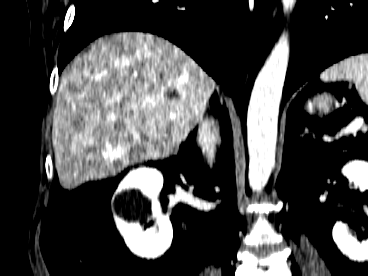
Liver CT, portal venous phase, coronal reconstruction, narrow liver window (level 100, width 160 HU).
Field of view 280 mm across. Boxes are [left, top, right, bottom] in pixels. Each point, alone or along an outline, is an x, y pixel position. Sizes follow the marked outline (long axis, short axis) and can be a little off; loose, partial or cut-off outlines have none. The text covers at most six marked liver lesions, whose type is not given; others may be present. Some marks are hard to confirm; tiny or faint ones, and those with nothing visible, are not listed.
- Findings: Hypoattenuating focal lesion in the right lobe, about 1.3 x 1.1 cm.
- Appearance: It is hypoattenuating to the liver parenchyma by about 65 HU (75 versus 140 HU). It is well circumscribed.
- Position: Its bounding box is [164, 87, 179, 99].
- Impression: Hypoattenuating focal lesion in the right lobe, 1.3 cm on this plane.